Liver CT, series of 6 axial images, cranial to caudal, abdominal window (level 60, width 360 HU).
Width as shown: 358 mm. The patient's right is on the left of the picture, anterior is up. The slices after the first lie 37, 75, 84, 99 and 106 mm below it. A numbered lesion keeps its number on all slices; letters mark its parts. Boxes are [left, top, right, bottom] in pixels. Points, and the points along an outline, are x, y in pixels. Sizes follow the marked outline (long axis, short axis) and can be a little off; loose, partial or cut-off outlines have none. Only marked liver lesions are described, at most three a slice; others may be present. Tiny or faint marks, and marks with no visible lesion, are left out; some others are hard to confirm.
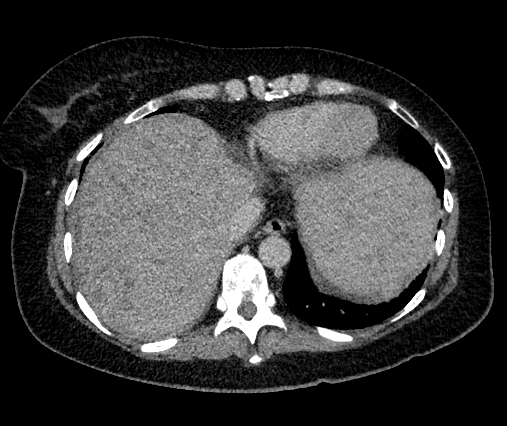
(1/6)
This slice shows at least two marked liver lesions. (1) 9 mm hypoattenuating lesion in the right liver lobe, toward the back, within [93, 289, 104, 300]. (2) Hypoattenuating focal lesion, 7 mm, in the right lobe, toward the back, within [124, 280, 132, 287]. At this size, both are too small to characterize.
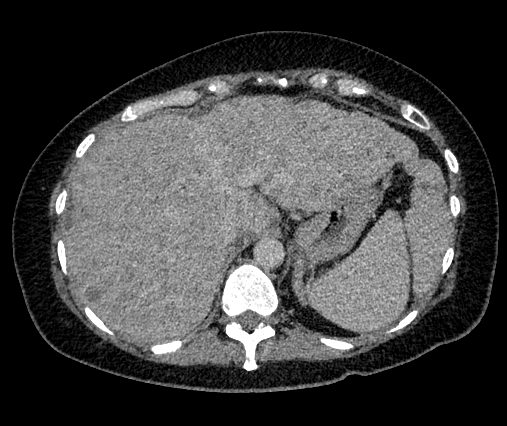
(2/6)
This slice shows at least two marked liver lesions. (3) 12 x 11 mm rounded hypoattenuating focal lesion in the right lobe, posteriorly, within [85, 287, 101, 301]. (4) Hypoattenuating focal lesion, 7 x 5 mm, in the left liver lobe, within [386, 152, 394, 159]. At this size, lesion 4 is too small to characterize. Lesion 3 is hypoattenuating to the liver parenchyma by about 40 HU (35 versus 75 HU).
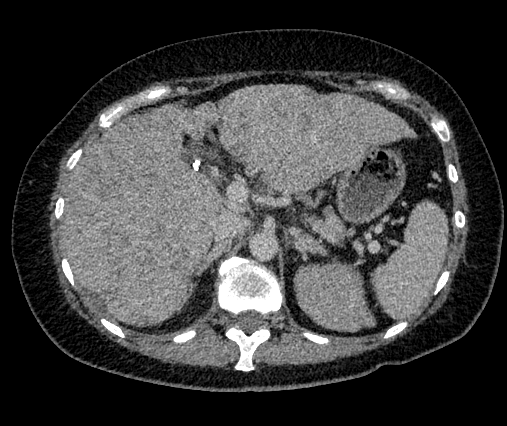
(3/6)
At least two marked liver lesions are seen on this slice. (5) Hypoattenuating lesion in the left hepatic lobe, at (237, 149). (6) Hypoattenuating lesion in the right lobe, toward the back, at (109, 292).
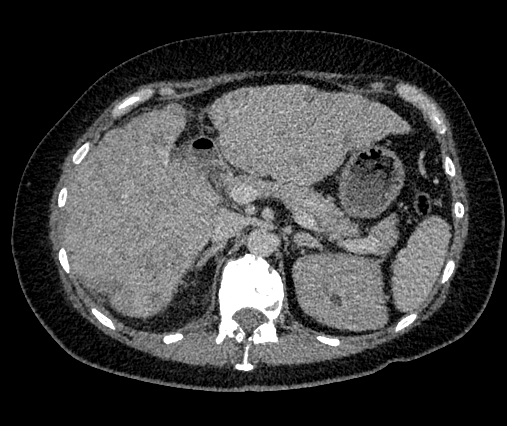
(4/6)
This slice shows at least three marked liver lesions. (6) Ovoid hypoattenuating focal lesion, 17 x 11 mm, in the right liver lobe, posteriorly, within [100, 280, 122, 294]. (7) Hypoattenuating lesion in the left liver lobe, abutting the liver capsule, at (309, 96). (8) Hypoattenuating lesion, 7 mm, in the right liver lobe, toward the back, within [151, 293, 159, 301]. At this size, lesion 8 is too small to characterize. Lesion 6's attenuation is about 45 HU; the adjacent liver is about 75 HU.
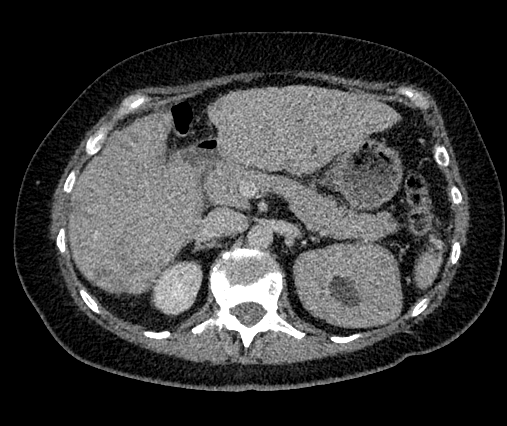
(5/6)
(6) There is a hypoattenuating mass lesion in the right liver lobe, toward the back. Its attenuation is about 60 HU; the adjacent liver is about 80 HU. It may consist of adjoining lesions. Location on the image: (101, 274).
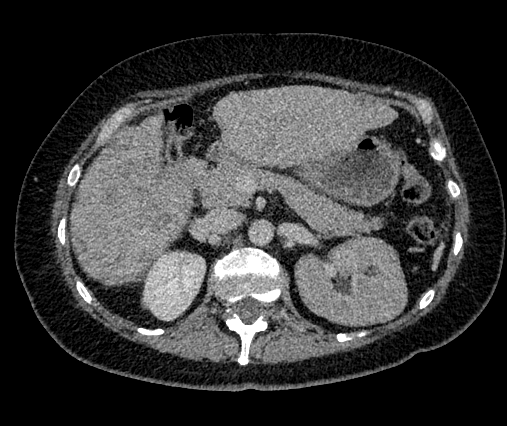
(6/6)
(9) Rounded hypoattenuating lesion in the right liver lobe, about 10 x 9 mm. Its attenuation is about 55 HU; the adjacent liver is about 80 HU. Location on the image: [157, 213, 171, 225].
Summary: More than 15 liver lesions are marked in the scan in both lobes.